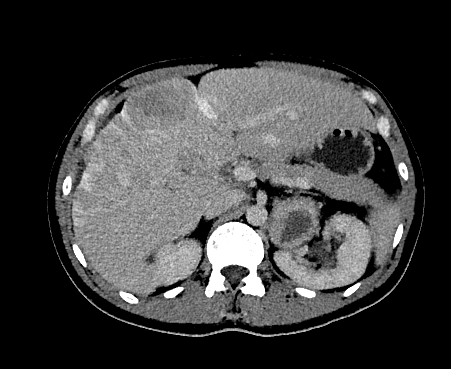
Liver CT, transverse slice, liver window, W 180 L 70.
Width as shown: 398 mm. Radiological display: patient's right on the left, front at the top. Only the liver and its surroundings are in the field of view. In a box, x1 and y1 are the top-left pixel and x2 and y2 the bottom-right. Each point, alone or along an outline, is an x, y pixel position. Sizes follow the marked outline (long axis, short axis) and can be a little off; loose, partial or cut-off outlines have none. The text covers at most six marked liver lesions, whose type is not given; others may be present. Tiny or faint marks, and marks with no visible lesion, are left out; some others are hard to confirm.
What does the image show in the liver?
There is a large slightly hypoattenuating lesion in the liver.
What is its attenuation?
It is hypoattenuating to the liver parenchyma by about 15 HU (70 versus 85 HU).
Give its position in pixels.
It lies at (147, 110).